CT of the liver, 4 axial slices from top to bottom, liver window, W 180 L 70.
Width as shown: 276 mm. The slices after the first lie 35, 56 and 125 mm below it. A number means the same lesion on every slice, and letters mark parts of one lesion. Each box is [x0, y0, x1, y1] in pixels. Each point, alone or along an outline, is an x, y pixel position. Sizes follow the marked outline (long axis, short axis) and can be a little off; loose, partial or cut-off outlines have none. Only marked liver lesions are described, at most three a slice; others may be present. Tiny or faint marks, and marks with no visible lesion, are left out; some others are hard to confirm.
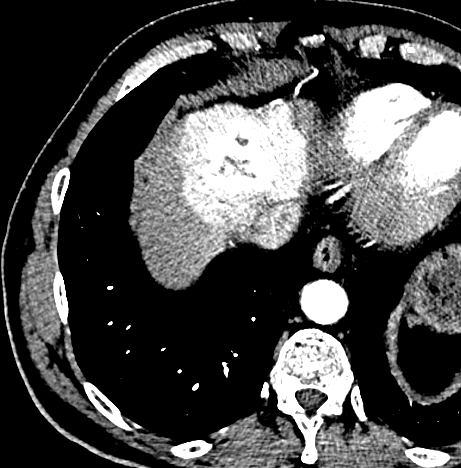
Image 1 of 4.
(1) A round hyperattenuating mass is seen in the liver, subcapsular; it measures about 89 by 77 mm on this slice. It measures about 165 HU against about 80 HU in the liver around it. Its attenuation is heterogeneous. Location on the image: [177, 98, 305, 227].
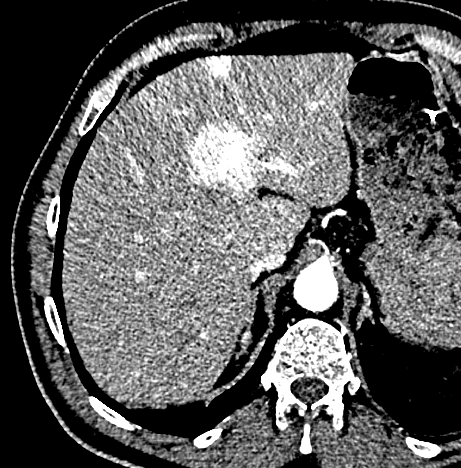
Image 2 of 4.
Two marked liver lesions are seen on this slice. (1) Hyperattenuating mass lesion, in the liver, at (215, 155). It is larger on the slices above. (2) 15 by 13 mm rounded hyperattenuating focal lesion in the left lobe, subcapsular, within [208, 56, 230, 76]. Lesion 1's attenuation is heterogeneous.
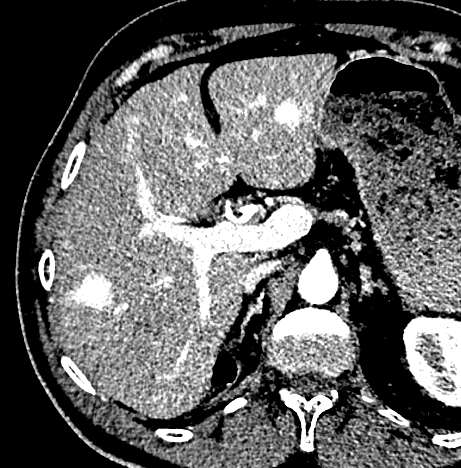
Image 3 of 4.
Two marked liver lesions are seen on this slice. (3) 17 by 16 mm round hyperattenuating lesion in the right lobe, within [81, 279, 106, 306]. (4) 13 by 11 mm rounded markedly hyperattenuating lesion in the left lobe, within [277, 106, 297, 123].
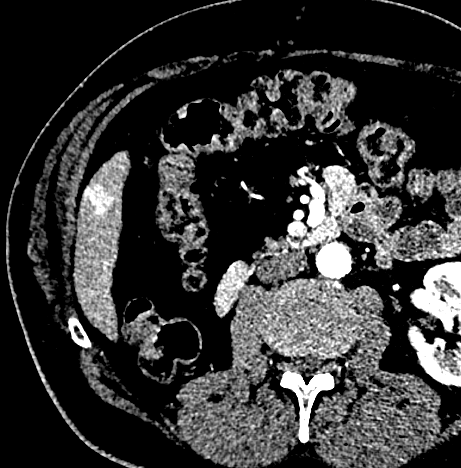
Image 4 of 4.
(5) Hyperattenuating lesion in the right lobe, subcapsular, about 17 by 14 mm. It measures about 150 HU against about 90 HU in the liver around it. Location on the image: [86, 185, 109, 211].
IMPRESSION: Five marked liver lesions are seen on these slices in both lobes.